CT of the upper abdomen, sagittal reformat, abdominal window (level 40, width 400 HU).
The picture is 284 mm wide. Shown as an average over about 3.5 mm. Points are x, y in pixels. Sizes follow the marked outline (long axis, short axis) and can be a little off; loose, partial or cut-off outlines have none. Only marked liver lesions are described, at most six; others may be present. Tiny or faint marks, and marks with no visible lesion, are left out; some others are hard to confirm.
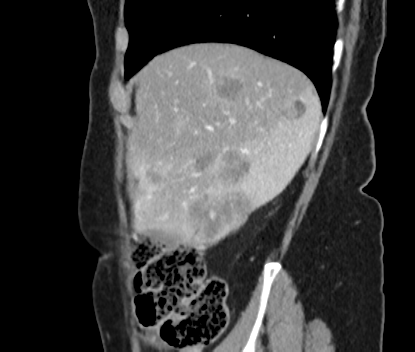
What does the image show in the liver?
This plane shows four marked liver lesions. (1) Hypoattenuating mass in the right hepatic lobe, 65 by 37 mm overall, at (210, 215). (2) 18 by 15 mm hypoattenuating focal lesion in the right lobe, at (228, 88). (3) Hypoattenuating focal lesion, in the right lobe, toward the back, at (298, 109). (4) Hypoattenuating focal lesion, in the right lobe, toward the front, at (153, 178). This plane passes near its edge.
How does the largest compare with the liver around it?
Lesion 1 measures about 80 HU against about 100 HU in the liver around it. Its attenuation is heterogeneous, from about 55 to 115 HU. It could be a cluster of lesions or two adjacent lesions that have merged.